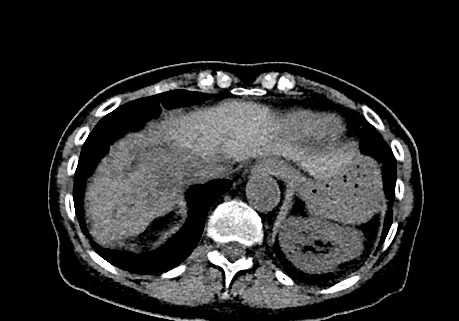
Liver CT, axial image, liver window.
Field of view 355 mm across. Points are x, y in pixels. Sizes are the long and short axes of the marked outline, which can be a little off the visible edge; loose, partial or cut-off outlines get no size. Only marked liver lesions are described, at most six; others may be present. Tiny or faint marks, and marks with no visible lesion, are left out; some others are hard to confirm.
FINDINGS: Lobulated mass mostly in the right hepatic lobe. This slice passes near its upper end. It may consist of adjoining lesions. Location on the image: (152, 157).
Summary: Lobulated mass mostly in the right hepatic lobe.